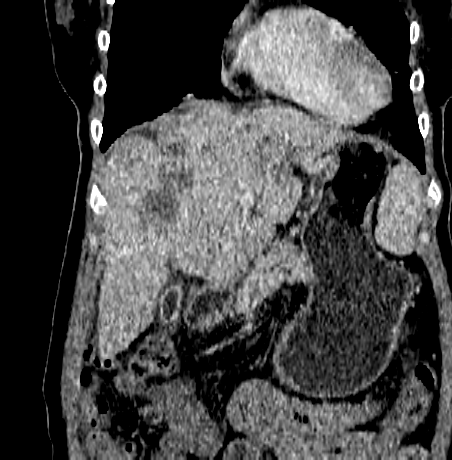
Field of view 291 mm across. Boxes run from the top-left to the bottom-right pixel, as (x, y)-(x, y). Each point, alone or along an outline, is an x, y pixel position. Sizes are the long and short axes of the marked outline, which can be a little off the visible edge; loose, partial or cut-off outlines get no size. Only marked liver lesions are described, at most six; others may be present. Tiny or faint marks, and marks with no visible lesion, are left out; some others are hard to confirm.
Abdominal CT, portal venous phase, coronal reformat, liver window, W 200 L 70.
This plane shows two marked liver lesions. (1) Large hypoattenuating lesion in the liver, at (174, 177). (2) Hypoattenuating lesion in the left hepatic lobe, at (277, 159). Lesion 1's attenuation is about 60 HU; the adjacent liver is about 95 HU. It is partially enhancing, ranging from about 30 to 95 HU. It could be a cluster of lesions or two adjacent lesions that have merged.